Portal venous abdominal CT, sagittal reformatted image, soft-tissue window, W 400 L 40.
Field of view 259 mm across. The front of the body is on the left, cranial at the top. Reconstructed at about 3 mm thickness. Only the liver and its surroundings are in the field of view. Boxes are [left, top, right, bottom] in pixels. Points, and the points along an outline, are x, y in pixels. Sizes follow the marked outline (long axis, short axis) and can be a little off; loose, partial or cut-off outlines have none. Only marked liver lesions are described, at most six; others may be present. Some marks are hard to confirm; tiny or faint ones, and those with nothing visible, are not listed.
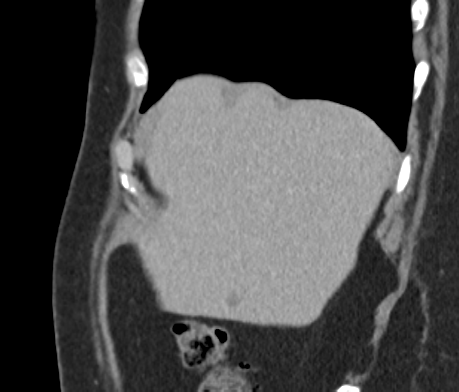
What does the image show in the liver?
A hypoattenuating focal lesion is seen in the right lobe; it measures about 0.9 cm on this plane. It is too small to characterize.
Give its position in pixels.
Location on the image: [226, 292, 240, 307].